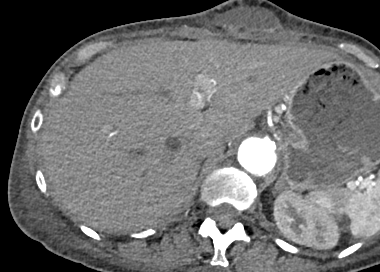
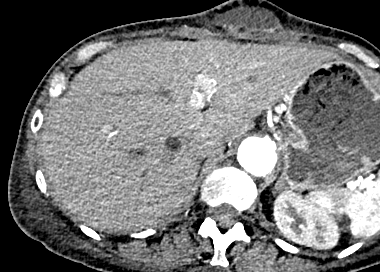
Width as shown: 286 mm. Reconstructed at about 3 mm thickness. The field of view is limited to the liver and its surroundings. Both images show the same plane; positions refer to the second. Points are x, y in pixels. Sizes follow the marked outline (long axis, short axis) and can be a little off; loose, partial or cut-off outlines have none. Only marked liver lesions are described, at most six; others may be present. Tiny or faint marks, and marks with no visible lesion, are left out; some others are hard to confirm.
Abdominal CT, axial image, soft-tissue window, then liver window.
Round hypoattenuating lesion in the liver, about 1.2 x 1.1 cm. Its attenuation is about 5 HU; the adjacent liver is about 60 HU. Location on the image: (172, 143).